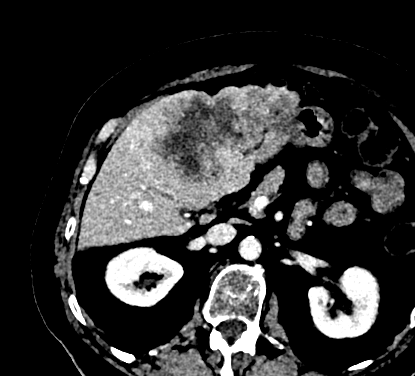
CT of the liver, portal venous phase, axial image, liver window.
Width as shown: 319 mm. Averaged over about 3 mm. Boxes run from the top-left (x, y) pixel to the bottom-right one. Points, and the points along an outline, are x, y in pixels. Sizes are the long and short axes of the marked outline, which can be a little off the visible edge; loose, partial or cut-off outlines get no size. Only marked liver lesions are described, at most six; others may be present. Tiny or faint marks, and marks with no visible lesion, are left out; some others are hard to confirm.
Large lobulated hypoattenuating mass lesion mostly in the left hepatic lobe. It is hypoattenuating to the liver parenchyma by about 40 HU (55 versus 95 HU). It enhances only in part, measuring from about 25 to 90 HU. It may consist of adjoining lesions. Location on the image: (196, 126).